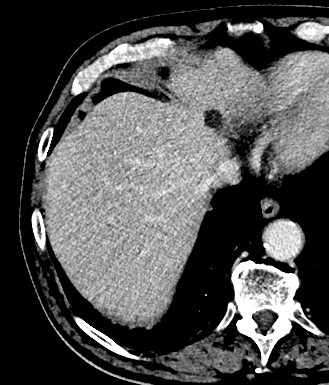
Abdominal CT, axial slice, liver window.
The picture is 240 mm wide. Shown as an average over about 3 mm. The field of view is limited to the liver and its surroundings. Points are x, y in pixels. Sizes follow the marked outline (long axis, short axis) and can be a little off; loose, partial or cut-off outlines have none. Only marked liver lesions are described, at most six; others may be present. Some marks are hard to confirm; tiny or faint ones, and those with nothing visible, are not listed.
Description: This slice shows a hypoattenuating focal lesion in the left hepatic lobe, about 1.3 x 1.2 cm. It is hypoattenuating to the liver parenchyma by about 75 HU (5 versus 80 HU). It is well circumscribed. Location on the image: (212, 117).
Impression: Hypoattenuating focal lesion in the left hepatic lobe, 1.3 cm on this slice.